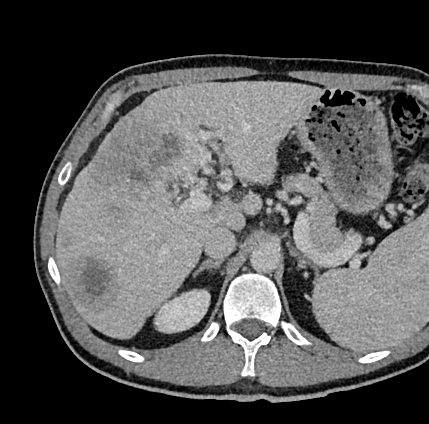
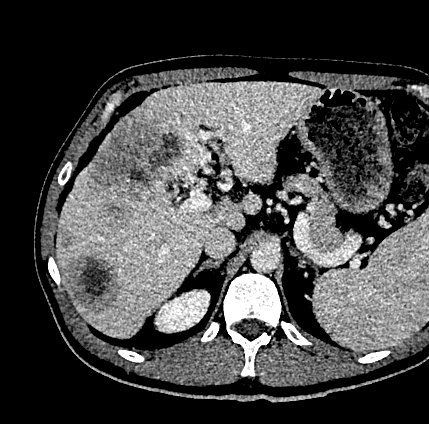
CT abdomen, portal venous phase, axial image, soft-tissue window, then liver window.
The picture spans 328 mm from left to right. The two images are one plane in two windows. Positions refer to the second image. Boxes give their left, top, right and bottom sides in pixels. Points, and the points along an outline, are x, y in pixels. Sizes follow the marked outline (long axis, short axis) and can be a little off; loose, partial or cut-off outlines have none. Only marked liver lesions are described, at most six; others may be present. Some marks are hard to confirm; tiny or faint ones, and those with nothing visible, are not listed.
There are four marked areas on this slice; they are parts of three liver lesions. (1a) Hypoattenuating part, 7.5 x 5.4 cm, mostly in the right hepatic lobe, outline (124, 121) (143, 123) (153, 127) (160, 133) (171, 133) (175, 135) (181, 143) (179, 156) (159, 169) (158, 177) (150, 187) (137, 188) (137, 198) (133, 197) (130, 191) (124, 186) (94, 186) (90, 177) (91, 167) (104, 143). (2) Hypoattenuating, poorly enhancing mass, 4.6 x 3.9 cm, in the right hepatic lobe, toward the back, outline (84, 256) (93, 256) (106, 261) (113, 268) (117, 276) (119, 287) (116, 297) (112, 304) (102, 311) (93, 311) (78, 303) (73, 298) (67, 284) (66, 275) (67, 268) (70, 263). (1b) Hypoattenuating part, in the right lobe, at (118, 210). (3) Hypoattenuating focal lesion, in the right liver lobe, at (66, 240). It is larger on the slices below. Part 1a's attenuation is about 60 HU; the adjacent liver is about 90 HU.